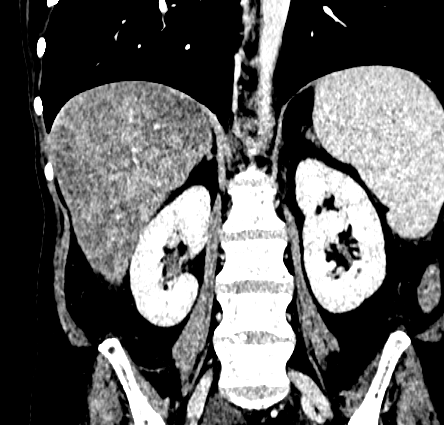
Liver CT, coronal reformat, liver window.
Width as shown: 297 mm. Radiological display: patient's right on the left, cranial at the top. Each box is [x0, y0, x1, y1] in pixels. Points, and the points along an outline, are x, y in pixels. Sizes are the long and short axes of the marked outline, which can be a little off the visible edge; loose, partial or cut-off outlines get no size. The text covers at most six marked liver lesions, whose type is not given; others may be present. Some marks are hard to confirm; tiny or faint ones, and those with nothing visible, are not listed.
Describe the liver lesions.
At least two marked liver lesions are seen on this plane. (1) Lobulated hypoattenuating mass lesion in the liver, at (188, 111). (2) Faintly hypoattenuating lesion in the right liver lobe, at (64, 164).
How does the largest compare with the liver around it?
Lesion 1 measures about 30 HU against about 50 HU in the liver around it. It could be a cluster of lesions or two adjacent lesions that have merged.